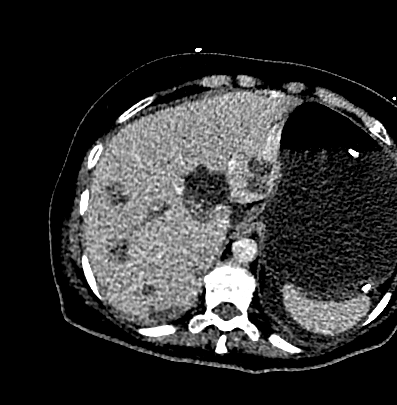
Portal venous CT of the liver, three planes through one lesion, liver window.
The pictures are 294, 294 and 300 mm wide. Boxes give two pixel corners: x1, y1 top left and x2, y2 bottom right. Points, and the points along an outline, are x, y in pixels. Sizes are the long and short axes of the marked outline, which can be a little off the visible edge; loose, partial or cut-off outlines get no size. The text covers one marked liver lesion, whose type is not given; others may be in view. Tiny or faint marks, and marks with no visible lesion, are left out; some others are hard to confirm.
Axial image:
A poorly enhancing, hypoattenuating lesion is seen in the right liver lobe; it measures about 19 by 16 mm on this slice. It measures about 55 HU against about 95 HU in the liver around it. Its edge follows 114,182 121,184 129,195 128,200 123,204 113,204 106,192 106,187.
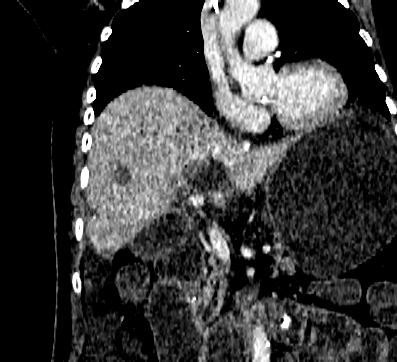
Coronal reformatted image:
Location on the image: (118, 172).
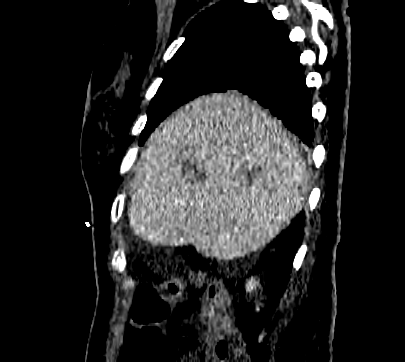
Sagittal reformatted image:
22 by 16 mm. Its outline runs through 184,159 197,159 201,169 205,173 205,177 202,183 191,183 191,181 188,180 187,177 182,175 182,165.
Summary: Poorly enhancing, hypoattenuating lesion in the right liver lobe.